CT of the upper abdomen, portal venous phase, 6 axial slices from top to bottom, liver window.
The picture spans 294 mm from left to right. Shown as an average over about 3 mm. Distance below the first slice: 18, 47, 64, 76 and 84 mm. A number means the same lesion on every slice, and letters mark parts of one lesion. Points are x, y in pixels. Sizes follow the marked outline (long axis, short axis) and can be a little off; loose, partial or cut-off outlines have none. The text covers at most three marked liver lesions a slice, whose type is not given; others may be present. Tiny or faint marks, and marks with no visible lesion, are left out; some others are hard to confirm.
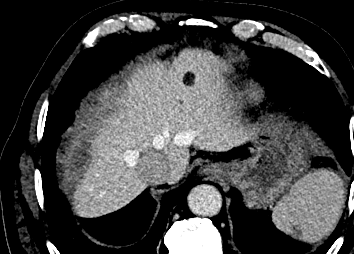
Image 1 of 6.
(1) A round hypoattenuating lesion is seen in the left liver lobe; it measures about 11 x 10 mm on this slice. It is hypoattenuating to the liver parenchyma by about 100 HU (5 versus 105 HU). It is well circumscribed. It lies at (189, 78).
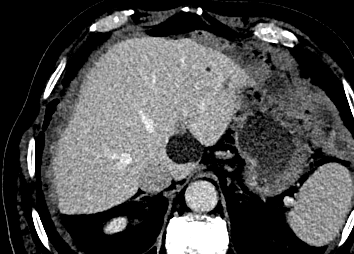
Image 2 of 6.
This slice shows at least two marked liver lesions. (2) Round hypoattenuating focal lesion, 29 x 27 mm, in the liver, at (182, 148). (3) Hypoattenuating focal lesion, 3 mm, in the left liver lobe, at (208, 69). At this size, lesion 3 is too small to characterize. Lesion 2 measures about 15 HU against about 100 HU in the liver around it. Its margin is well defined.
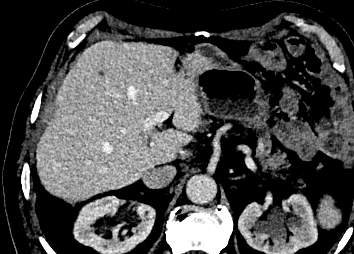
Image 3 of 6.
(4) Hypoattenuating focal lesion in the liver, about 5 mm. It is too small to characterize. Position: (101, 73).
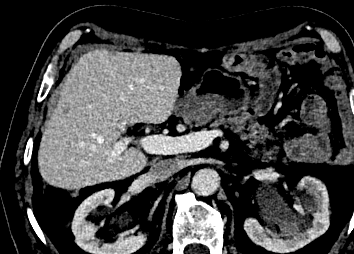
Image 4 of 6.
(5) This slice shows a hypoattenuating lesion in the right hepatic lobe, about 4 mm. It is too small to characterize. Location on the image: (65, 110).
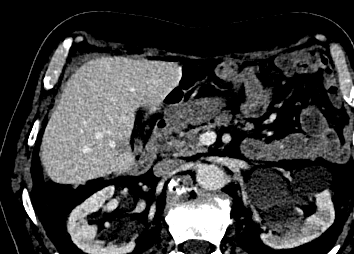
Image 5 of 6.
(6) This slice shows a hypoattenuating lesion in the right liver lobe, about 10 x 9 mm. It is hypoattenuating to the liver parenchyma by about 30 HU (75 versus 105 HU). Position: (122, 146).
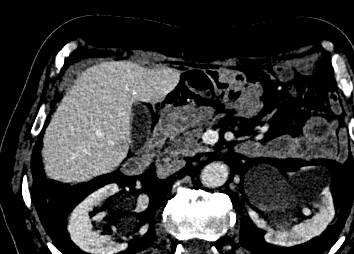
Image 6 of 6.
(6) Hypoattenuating lesion in the right liver lobe. This slice passes near its lower end. Location on the image: (122, 144).
IMPRESSION: Six marked liver lesions are seen on these slices in both lobes. The largest has a longest axial diameter of 29 mm over all slices, spans 30 mm from top to bottom and holds about 12 mL.